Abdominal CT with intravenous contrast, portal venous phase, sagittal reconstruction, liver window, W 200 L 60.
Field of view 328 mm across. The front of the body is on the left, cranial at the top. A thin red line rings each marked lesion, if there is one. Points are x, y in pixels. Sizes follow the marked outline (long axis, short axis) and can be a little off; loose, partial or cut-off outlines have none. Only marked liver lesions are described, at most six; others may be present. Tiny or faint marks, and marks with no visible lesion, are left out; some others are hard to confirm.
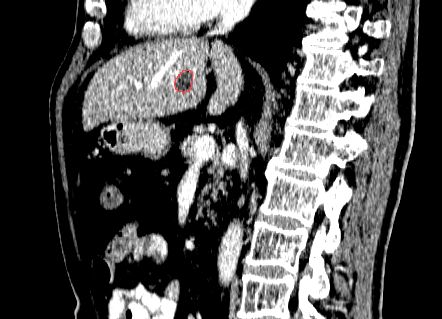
{"findings": "Hypoattenuating lesion in the left lobe, about 16 by 12 mm.", "appearance": "It is hypoattenuating to the liver parenchyma by about 70 HU (25 versus 95 HU). Its margin is well defined.", "impression": "Hypoattenuating lesion in the left lobe, up to 1.6 cm here."}